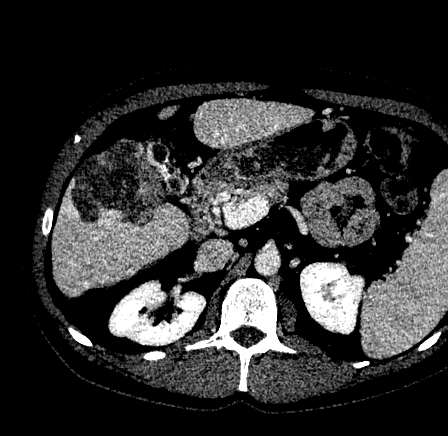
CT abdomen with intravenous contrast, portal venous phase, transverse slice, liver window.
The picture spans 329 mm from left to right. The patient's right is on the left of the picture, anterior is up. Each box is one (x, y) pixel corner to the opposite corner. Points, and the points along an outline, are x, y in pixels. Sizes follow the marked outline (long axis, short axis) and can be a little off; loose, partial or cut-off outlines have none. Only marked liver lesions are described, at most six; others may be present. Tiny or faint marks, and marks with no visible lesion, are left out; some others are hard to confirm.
Findings: There is a large hypoattenuating lesion mostly in the right hepatic lobe, subcapsular. It measures about 50 HU against about 115 HU in the liver around it. It enhances only in part, measuring from about 25 to 90 HU. Location on the image: (124, 179).
Summary: Large hypoattenuating lesion mostly in the right hepatic lobe.